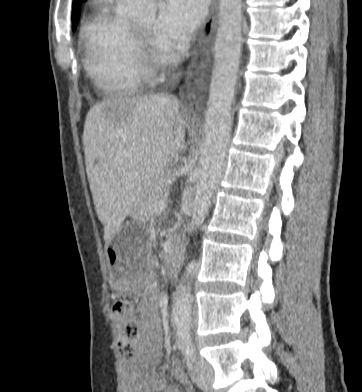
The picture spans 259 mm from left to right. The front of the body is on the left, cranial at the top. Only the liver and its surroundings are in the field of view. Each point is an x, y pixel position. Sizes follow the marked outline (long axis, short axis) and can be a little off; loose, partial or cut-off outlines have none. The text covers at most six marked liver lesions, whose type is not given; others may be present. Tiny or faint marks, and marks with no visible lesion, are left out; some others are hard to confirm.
Portal venous liver CT, sagittal reconstruction, abdominal window (level 40, width 400 HU).
- Findings: Two marked liver lesions are seen on this plane. (1) Hypoattenuating focal lesion, in the left lobe, at (117, 110). (2) Hypoattenuating lesion, 5 mm, in the left hepatic lobe, at (96, 162). At this size, lesion 2 is too small to characterize.
- Appearance: Lesion 1 measures about 75 HU against about 100 HU in the liver around it.
- Impression: Two liver lesions in the left lobe on this plane.